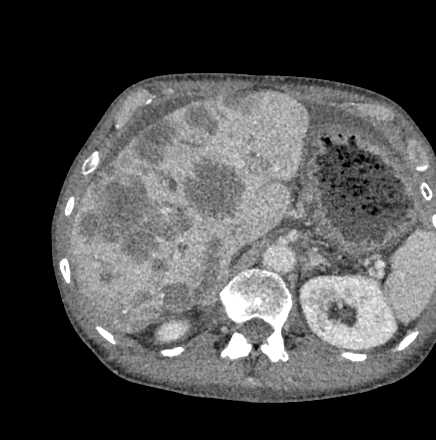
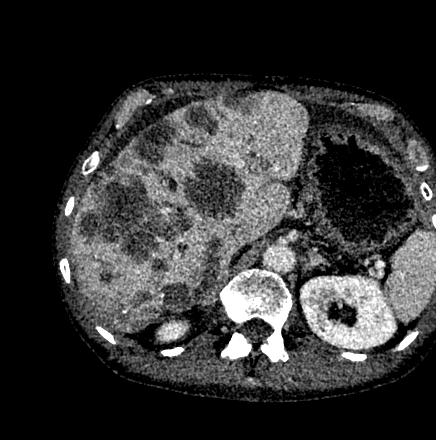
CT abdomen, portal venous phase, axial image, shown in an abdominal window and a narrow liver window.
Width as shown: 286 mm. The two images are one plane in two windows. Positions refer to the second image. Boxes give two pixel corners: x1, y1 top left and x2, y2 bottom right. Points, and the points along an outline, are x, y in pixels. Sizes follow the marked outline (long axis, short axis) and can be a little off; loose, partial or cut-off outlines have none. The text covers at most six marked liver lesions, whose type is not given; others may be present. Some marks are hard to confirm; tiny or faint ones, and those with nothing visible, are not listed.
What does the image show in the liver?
There are at least six marked areas on this slice; they are parts of at least two liver lesions. (1a) Hypoattenuating part mainly in the right lobe, 7.5 x 5.6 cm overall, within x1=77 y1=173 x2=190 y2=260. (1b) Large hypoattenuating part, mostly in the right hepatic lobe, at (192, 291). (1c) Large hypoattenuating part in the liver, at (190, 128). (1d) Poorly enhancing, hypoattenuating part, 4.4 x 3.8 cm, in the liver, within x1=184 y1=157 x2=244 y2=218. (1e) Hypoattenuating part in the left lobe, at (241, 100). (2) 1.0 x 0.9 cm rounded poorly enhancing, hypoattenuating lesion in the right hepatic lobe, toward the back, within x1=100 y1=270 x2=113 y2=283.
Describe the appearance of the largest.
Part 1a measures about 55 HU against about 110 HU in the liver around it. It is partially enhancing, ranging from about 30 to 95 HU. It may consist of adjoining lesions.